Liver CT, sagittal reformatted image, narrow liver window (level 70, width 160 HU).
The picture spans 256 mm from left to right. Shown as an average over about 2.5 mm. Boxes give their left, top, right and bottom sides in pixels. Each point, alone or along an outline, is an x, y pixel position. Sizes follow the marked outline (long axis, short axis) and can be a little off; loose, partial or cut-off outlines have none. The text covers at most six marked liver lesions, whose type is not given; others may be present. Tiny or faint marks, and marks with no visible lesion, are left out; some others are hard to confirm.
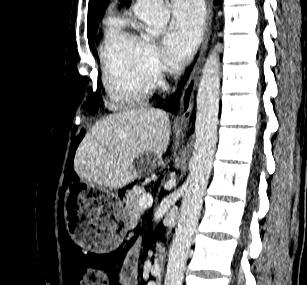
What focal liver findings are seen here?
There is a hypoattenuating focal lesion in the liver, measuring about 2.3 x 1.8 cm.
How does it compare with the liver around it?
Its attenuation is about 50 HU; the adjacent liver is about 95 HU.
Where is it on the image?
Position: left=133, top=150, right=156, bottom=174.